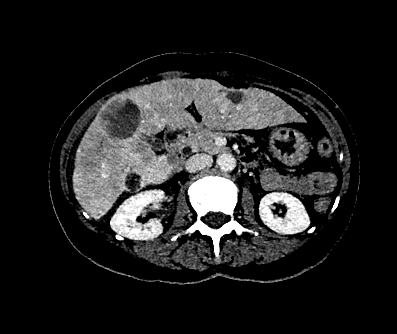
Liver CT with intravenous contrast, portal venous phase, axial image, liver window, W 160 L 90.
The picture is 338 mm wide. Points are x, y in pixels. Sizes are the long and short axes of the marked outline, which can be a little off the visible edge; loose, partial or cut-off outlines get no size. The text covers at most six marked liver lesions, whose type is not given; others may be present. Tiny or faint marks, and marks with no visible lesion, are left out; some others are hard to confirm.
On this image: This slice shows at least three marked liver lesions. (1) 3.4 x 3.3 cm poorly enhancing, hypoattenuating mass lesion in the right lobe, toward the front, at (121, 119). (2) 1.4 x 1.2 cm hypoattenuating lesion in the left lobe, at (235, 96). (3) Round hypoattenuating lesion, 1.3 x 1.2 cm, in the right hepatic lobe, at (132, 180). Lesion 1 measures about 45 HU against about 100 HU in the liver around it.
Conclusion: Multiple liver lesions in both lobes, up to 3.4 cm here. All are hypoattenuating to the liver.